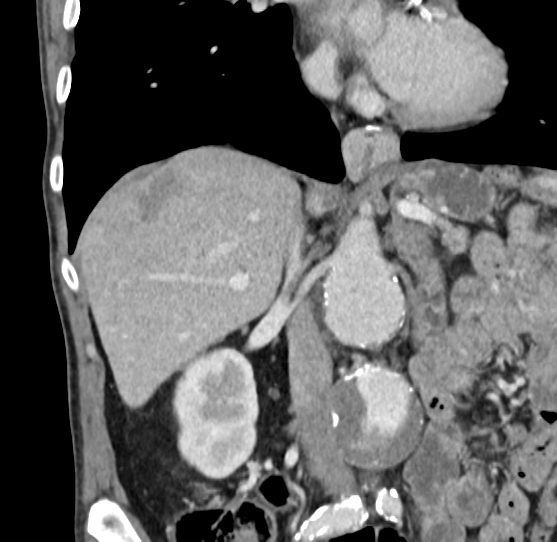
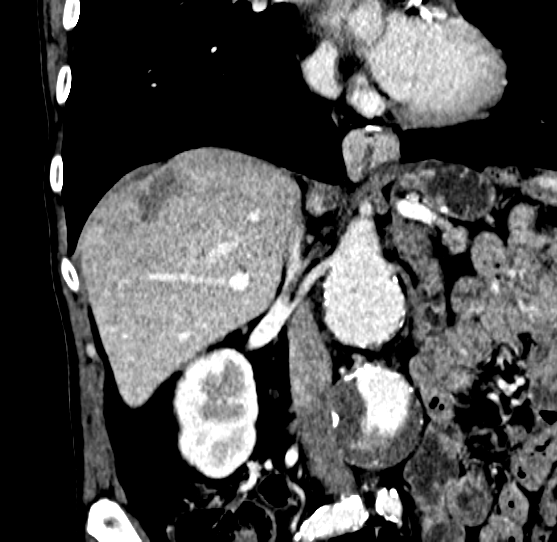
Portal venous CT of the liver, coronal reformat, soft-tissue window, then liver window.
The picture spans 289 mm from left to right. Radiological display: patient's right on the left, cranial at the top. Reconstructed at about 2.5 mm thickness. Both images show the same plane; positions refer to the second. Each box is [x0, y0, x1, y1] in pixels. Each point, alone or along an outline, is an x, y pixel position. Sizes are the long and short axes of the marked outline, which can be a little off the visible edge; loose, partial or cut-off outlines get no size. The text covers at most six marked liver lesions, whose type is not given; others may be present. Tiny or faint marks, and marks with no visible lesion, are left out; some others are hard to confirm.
Ovoid hypoattenuating lesion in the right lobe, about 2.9 x 1.7 cm. Its attenuation is about 70 HU; the adjacent liver is about 95 HU. Its outline runs through 168,170 176,175 182,185 182,190 177,196 174,196 167,202 155,219 145,221 141,217 136,195 154,175 167,172.